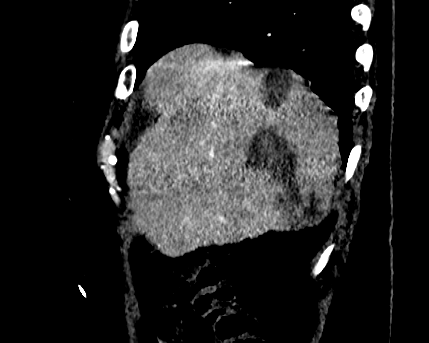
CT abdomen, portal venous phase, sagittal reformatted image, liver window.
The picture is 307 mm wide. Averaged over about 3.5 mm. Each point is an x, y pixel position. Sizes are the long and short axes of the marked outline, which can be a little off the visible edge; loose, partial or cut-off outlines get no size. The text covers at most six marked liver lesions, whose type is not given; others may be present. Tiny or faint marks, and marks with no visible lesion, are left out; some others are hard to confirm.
Three focal liver lesions are marked on this plane. (1) Hypoattenuating, poorly enhancing lesion in the right liver lobe, 7.8 x 3.9 cm overall, at (269, 151). (2) 3.2 x 2.1 cm ovoid hypoattenuating lesion in the right lobe, toward the back, subcapsular, at (276, 83). (3) Mildly hypoattenuating focal lesion in the right lobe, at (185, 122). Lesion 1's attenuation is about 40 HU; the adjacent liver is about 80 HU. It could be a cluster of lesions or two adjacent lesions that have merged.